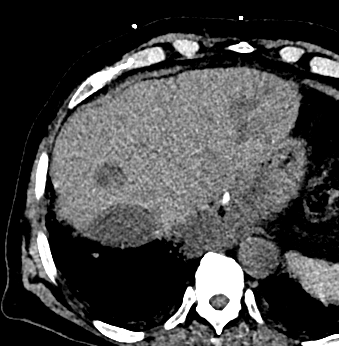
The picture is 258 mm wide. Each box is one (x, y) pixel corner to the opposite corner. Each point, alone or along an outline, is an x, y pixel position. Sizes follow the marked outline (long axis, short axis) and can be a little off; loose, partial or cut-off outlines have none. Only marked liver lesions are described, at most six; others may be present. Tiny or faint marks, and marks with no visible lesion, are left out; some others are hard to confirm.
Abdominal CT, axial slice, narrow liver window (level 40, width 200 HU).
FINDINGS: This slice shows three marked liver lesions. (1) Oval focal lesion in the right liver lobe, at (120, 225). This slice passes near its upper end. (2) Lesion, in the left lobe, at (243, 107). (3) Focal lesion, 23 x 19 mm, in the right lobe, within (95, 163) to (124, 186).
IMPRESSION: Multiple liver lesions in both lobes.